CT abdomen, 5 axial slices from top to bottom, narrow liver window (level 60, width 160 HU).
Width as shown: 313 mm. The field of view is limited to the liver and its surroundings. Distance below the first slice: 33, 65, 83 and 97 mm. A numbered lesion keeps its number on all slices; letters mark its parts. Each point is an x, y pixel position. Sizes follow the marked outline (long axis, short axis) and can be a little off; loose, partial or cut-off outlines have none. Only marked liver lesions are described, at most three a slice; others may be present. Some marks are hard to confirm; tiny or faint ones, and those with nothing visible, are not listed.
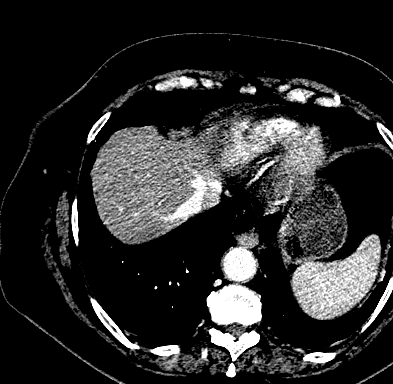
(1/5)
No liver lesion is outlined on this slice. The liver measures about 65 HU.
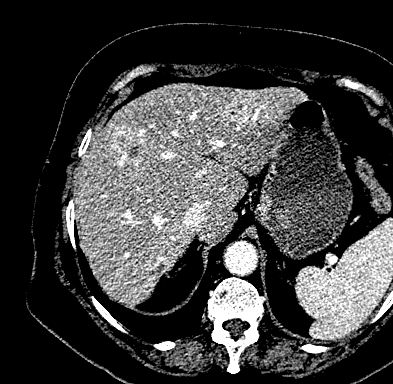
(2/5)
Two marked liver lesions are seen on this slice. (1) Hypoattenuating lesion in the liver, at (132, 150). (2) 10 by 8 mm hypoattenuating focal lesion in the right liver lobe, posteriorly, abutting the liver capsule, at (161, 269). Lesion 1 is hypoattenuating to the liver parenchyma by about 30 HU (55 versus 85 HU).
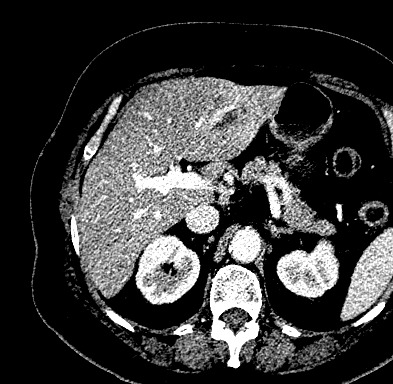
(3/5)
Two focal liver lesions are marked on this slice. (3) Lesion, in the left liver lobe, at (225, 117). (4) Hypoattenuating focal lesion, in the left hepatic lobe, at (243, 110).
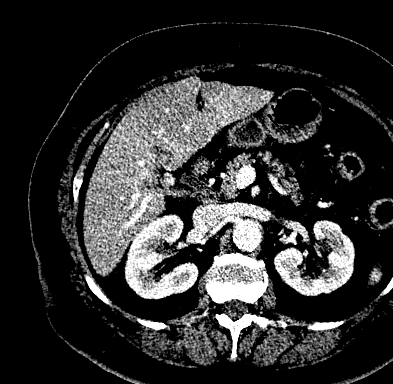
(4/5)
Two focal liver lesions are marked on this slice. (5) Hypoattenuating focal lesion, in the liver, at (162, 156). (6) Hypoattenuating focal lesion, in the right lobe, at (149, 185). Lesion 5 is hypoattenuating to the liver parenchyma by about 20 HU (60 versus 80 HU).
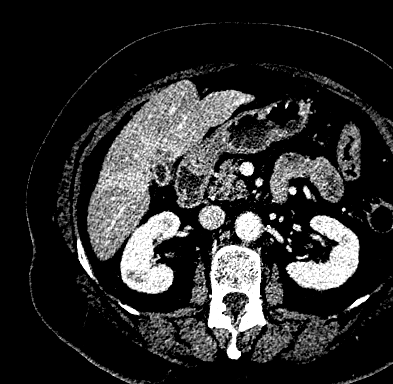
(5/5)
(5) There is a hypoattenuating focal lesion in the liver. It is larger on the slices above. Location on the image: (162, 157).
IMPRESSION: These slices show six marked liver lesions in both lobes.